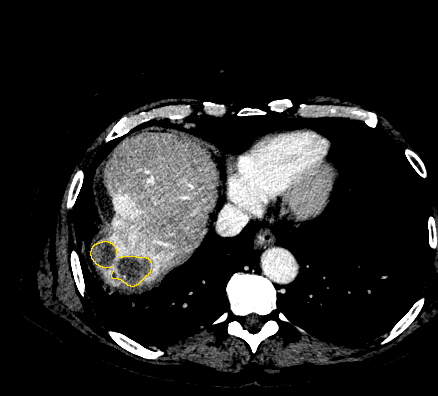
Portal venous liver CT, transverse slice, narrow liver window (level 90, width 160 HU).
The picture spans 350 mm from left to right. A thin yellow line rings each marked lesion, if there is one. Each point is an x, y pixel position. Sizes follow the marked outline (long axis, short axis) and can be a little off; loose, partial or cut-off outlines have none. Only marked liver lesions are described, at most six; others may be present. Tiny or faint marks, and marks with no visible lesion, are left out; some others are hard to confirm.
Poorly enhancing, hypoattenuating lesion in the right liver lobe, toward the back, about 49 x 23 mm overall. It is hypoattenuating to the liver parenchyma by about 65 HU (55 versus 120 HU). It may consist of adjoining lesions.